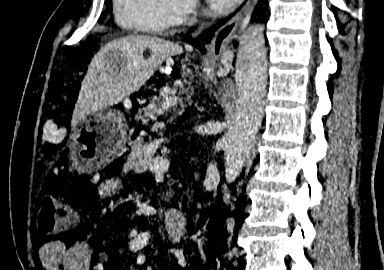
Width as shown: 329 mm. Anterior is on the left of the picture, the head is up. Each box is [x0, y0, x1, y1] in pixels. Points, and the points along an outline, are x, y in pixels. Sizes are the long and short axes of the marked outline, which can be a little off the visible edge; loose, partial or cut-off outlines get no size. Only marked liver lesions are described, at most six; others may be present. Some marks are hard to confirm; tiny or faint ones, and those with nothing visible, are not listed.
Abdominal CT with intravenous contrast, portal venous phase, sagittal reformat, narrow liver window (level 60, width 200 HU).
Two marked liver lesions are seen on this plane. (1) Oval hypoattenuating focal lesion, in the left lobe, at (116, 60). This plane passes near its edge. (2) Hypoattenuating lesion, 8 mm, in the left liver lobe, within [143, 48, 151, 57]. Lesion 2 is too small to characterize. Lesion 1 is hypoattenuating to the liver parenchyma by about 30 HU (55 versus 85 HU).